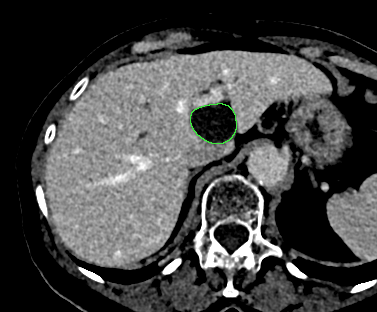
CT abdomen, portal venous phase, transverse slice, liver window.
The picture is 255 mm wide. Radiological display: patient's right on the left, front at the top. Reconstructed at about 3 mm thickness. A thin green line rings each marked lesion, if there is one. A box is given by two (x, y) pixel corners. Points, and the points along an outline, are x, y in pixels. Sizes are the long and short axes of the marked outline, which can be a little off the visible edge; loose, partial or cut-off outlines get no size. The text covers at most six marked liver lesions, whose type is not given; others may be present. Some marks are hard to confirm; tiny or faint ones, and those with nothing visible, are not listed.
FINDINGS: This slice shows a hypoattenuating lesion in the liver, about 31 x 27 mm. It is hypoattenuating to the liver parenchyma by about 100 HU (15 versus 115 HU). It is well defined.
Impression: Hypoattenuating lesion in the liver, 3.1 cm on this slice.